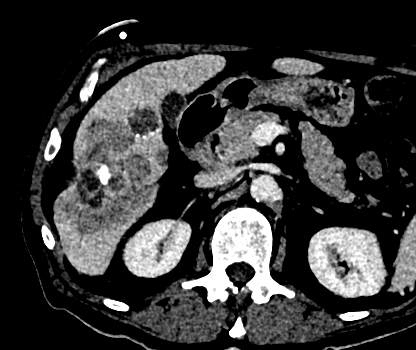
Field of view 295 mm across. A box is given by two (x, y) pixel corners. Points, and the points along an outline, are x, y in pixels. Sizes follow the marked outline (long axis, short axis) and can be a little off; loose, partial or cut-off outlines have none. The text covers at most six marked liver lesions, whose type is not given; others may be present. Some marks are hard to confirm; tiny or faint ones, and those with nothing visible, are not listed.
Portal venous CT of the liver, transverse slice, liver window.
This slice shows two marked areas that join into one lesion outside it. (1a) Hypoattenuating part, 103 x 59 mm overall, in the right liver lobe, outline (143, 107) (154, 110) (160, 122) (157, 130) (141, 137) (135, 145) (135, 149) (151, 163) (148, 179) (152, 189) (150, 198) (124, 222) (93, 234) (81, 235) (58, 212) (56, 203) (76, 174) (76, 161) (84, 147) (83, 130) (94, 118) (122, 121) (135, 109). (1b) Hypoattenuating part, 12 x 9 mm, in the right hepatic lobe, abutting the liver capsule, outline (160, 150) (165, 150) (168, 155) (167, 162) (164, 165) (160, 164) (156, 159) (156, 154). Part 1a's attenuation is about 75 HU; the adjacent liver is about 110 HU. Its attenuation is heterogeneous, from about 35 to 110 HU. Its outline is notched, as when neighboring lesions touch. It contains markedly hyperattenuating material (over 300 HU) at (104, 176).